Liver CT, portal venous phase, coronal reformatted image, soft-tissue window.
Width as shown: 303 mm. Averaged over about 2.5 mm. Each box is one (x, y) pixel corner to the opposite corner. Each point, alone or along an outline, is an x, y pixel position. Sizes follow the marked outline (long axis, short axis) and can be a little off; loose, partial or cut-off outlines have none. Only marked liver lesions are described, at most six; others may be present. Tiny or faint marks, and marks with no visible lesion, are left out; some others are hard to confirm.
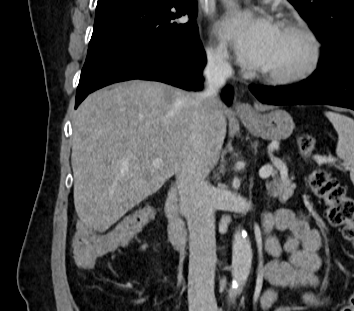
At least three marked liver lesions are seen on this plane. (1) Round poorly enhancing, hypoattenuating lesion, 14 by 12 mm, in the liver, abutting the liver capsule, outline 166,88 170,88 175,91 176,97 175,100 171,103 165,102 162,98 163,91. (2) 9 mm hypoattenuating lesion in the right liver lobe, outline 144,172 150,172 152,175 152,178 150,180 144,179 143,177. (3) Hypoattenuating lesion, in the right hepatic lobe, at (84, 136). Lesion 1 measures about 55 HU against about 85 HU in the liver around it.